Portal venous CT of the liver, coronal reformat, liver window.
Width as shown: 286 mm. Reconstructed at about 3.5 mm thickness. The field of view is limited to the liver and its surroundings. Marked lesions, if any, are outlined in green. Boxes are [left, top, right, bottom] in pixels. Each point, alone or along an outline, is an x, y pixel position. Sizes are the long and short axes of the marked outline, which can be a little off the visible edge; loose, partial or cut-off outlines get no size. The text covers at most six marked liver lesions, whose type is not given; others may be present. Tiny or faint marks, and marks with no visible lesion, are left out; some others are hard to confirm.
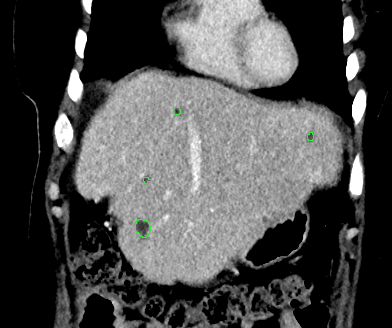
This plane shows four marked liver lesions. (1) 13 by 10 mm hypoattenuating, poorly enhancing focal lesion in the liver, at (142, 227). (2) 5 mm hypoattenuating lesion in the liver, at (176, 111). (3) 5 mm hypoattenuating lesion in the left hepatic lobe, at (310, 137). (4) Hypoattenuating lesion, 4 mm, in the liver, at (145, 179). At this size, lesions 2, 3 and 4 are too small to characterize. Lesion 1's attenuation is about 45 HU; the adjacent liver is about 100 HU. It is well defined.